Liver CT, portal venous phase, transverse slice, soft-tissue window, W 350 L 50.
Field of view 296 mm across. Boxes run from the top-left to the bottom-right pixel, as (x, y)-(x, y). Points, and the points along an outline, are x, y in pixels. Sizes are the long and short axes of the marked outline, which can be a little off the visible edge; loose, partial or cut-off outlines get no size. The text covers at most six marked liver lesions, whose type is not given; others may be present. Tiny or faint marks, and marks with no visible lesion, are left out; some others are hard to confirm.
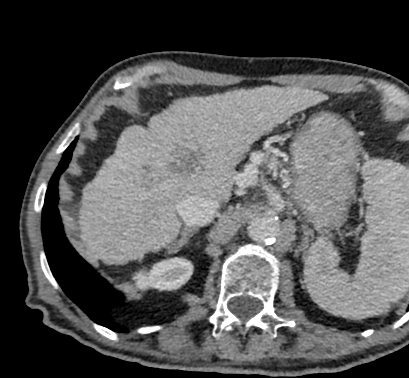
- Findings: Two marked liver lesions are seen on this slice. (1) Hypoattenuating focal lesion, in the liver, at (183, 157). (2) Hypoattenuating focal lesion in the right liver lobe, at (146, 168).
- Appearance: Lesion 1's attenuation is about 65 HU; the adjacent liver is about 95 HU.
- Impression: Two liver lesions on this slice.